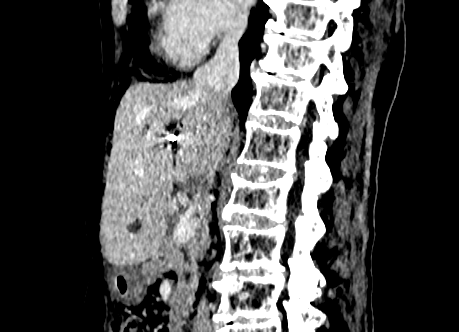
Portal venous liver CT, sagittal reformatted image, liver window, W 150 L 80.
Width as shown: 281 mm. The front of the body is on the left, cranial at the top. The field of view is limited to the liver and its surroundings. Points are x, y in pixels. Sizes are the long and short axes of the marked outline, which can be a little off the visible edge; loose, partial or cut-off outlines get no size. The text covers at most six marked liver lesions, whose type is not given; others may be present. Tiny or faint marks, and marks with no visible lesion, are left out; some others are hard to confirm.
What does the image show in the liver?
There is a hypoattenuating focal lesion in the left hepatic lobe, measuring about 1.0 x 0.8 cm.
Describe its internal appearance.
It is hypoattenuating to the liver parenchyma by about 65 HU (40 versus 105 HU). Its margin is well defined.
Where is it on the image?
Position: (135, 226).